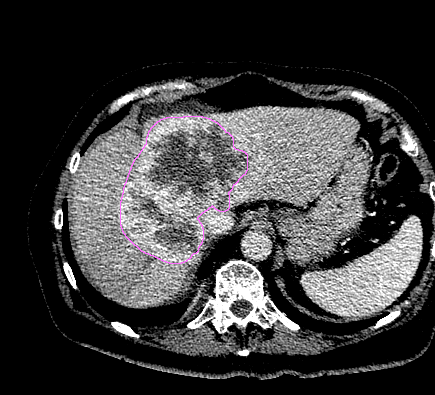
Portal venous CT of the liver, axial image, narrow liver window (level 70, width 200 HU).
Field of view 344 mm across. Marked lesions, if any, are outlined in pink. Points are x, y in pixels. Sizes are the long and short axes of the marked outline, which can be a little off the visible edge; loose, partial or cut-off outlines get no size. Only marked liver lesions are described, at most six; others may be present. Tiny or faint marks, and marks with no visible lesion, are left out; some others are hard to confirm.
- Findings: A heterogeneously enhancing mass lesion is seen in the liver; it measures about 118 by 84 mm on this slice.
- Appearance: It is partially enhancing, ranging from about 20 to 135 HU.
- Impression: Heterogeneously enhancing mass lesion in the liver, 11.8 cm on this slice.